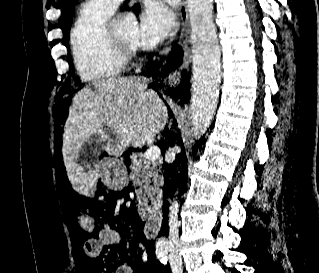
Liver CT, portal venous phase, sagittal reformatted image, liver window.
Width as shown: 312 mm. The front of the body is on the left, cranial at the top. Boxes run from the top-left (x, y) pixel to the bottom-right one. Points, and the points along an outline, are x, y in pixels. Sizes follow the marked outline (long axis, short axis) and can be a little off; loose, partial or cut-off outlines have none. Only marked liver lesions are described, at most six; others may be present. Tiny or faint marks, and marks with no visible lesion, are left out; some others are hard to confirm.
Findings: There is a lobulated hypoattenuating mass in the left lobe. It is hypoattenuating to the liver parenchyma by about 45 HU (35 versus 80 HU). It is partially enhancing, ranging from about 10 to 70 HU. It could be a cluster of lesions or two adjacent lesions that have merged. Location on the image: (88, 155).
Impression: Lobulated hypoattenuating mass in the left lobe on this plane.